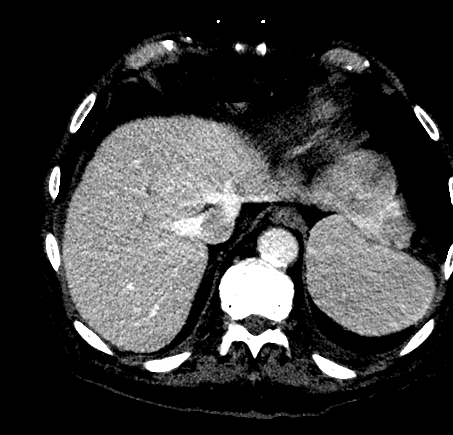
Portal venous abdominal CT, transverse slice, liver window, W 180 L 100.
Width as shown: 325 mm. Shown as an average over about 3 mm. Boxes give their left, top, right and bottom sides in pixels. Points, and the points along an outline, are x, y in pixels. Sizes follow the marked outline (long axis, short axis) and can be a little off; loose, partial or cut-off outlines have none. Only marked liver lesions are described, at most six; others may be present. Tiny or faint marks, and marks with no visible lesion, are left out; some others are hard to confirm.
On this image: There is a faintly hypoattenuating lesion mainly in the left lobe, subcapsular, measuring about 50 x 49 mm. Its attenuation is about 105 HU; the adjacent liver is about 120 HU. It shows heterogeneous contrast enhancement, from about 70 to 130 HU. Position: left=329, top=149, right=396, bottom=218.
Conclusion: Faintly hypoattenuating lesion, 5.0 cm, mainly in the left lobe.